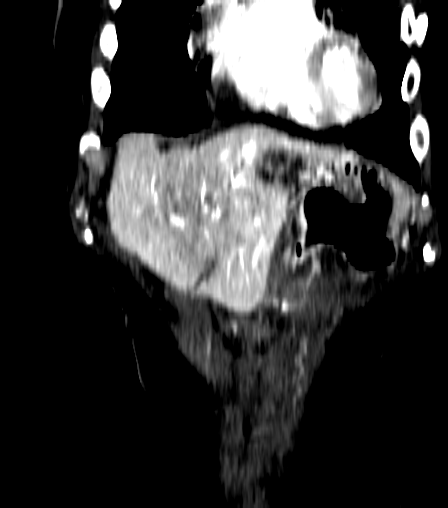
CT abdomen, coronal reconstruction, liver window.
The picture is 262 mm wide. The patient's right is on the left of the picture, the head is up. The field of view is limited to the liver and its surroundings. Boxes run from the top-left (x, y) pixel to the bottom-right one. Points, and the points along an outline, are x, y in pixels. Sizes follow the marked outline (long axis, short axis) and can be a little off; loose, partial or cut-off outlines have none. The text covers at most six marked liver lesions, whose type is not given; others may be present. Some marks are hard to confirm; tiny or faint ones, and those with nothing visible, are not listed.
There is a hypoattenuating lesion in the left hepatic lobe, measuring about 32 x 28 mm. It is hypoattenuating to the liver parenchyma by about 65 HU (75 versus 140 HU). Its attenuation is heterogeneous, from about 45 to 105 HU. Position: (256, 145) to (306, 191).